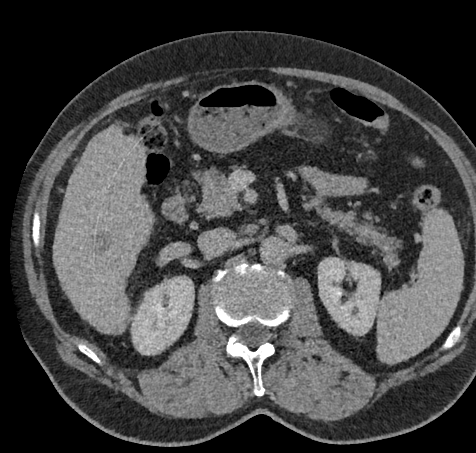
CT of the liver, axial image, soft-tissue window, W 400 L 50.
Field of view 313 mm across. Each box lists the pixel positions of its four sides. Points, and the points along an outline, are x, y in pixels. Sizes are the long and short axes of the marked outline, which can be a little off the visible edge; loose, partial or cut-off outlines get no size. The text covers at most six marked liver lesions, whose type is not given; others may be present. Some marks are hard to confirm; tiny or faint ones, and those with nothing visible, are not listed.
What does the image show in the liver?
A rounded hypoattenuating lesion is seen in the right hepatic lobe; it measures about 16 by 14 mm on this slice.
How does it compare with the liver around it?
Its attenuation is about 50 HU; the adjacent liver is about 80 HU.
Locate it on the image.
Location on the image: left=90, top=232, right=113, bottom=254.